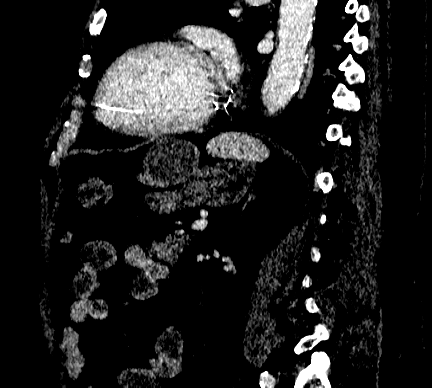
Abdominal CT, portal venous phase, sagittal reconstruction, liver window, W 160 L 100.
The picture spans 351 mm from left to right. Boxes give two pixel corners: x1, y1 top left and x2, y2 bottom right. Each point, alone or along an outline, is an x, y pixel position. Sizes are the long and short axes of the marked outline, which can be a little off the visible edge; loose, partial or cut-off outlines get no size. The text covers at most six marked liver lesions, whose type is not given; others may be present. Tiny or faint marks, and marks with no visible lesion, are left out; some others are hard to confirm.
FINDINGS: A lesion is seen in the left lobe; it measures about 48 by 38 mm on this plane. It enhances only in part, measuring from about 20 to 70 HU. Position: x1=143 y1=140 x2=199 y2=186.
Conclusion: Lesion, 4.8 cm, in the left lobe.